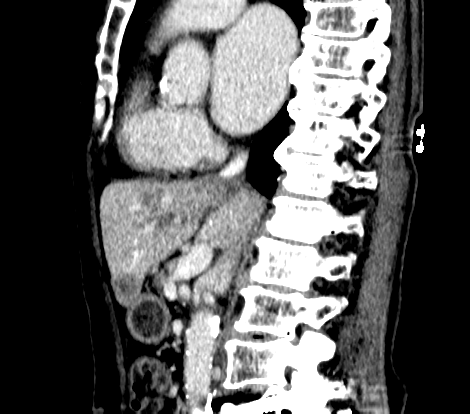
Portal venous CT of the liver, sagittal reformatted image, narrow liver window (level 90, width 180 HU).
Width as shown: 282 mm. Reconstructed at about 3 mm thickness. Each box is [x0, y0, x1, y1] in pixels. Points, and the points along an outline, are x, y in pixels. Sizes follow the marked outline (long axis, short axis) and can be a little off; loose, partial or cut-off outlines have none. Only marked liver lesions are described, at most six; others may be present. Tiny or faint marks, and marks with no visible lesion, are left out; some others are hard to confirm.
Description: Two focal liver lesions are marked on this plane. (1) Mildly hypoattenuating focal lesion in the left lobe, at (151, 197). Only its margin lies in this plane. (2) 1.4 x 1.3 cm round hypoattenuating focal lesion in the left lobe, within [115, 274, 137, 294]. Lesion 1's attenuation is about 95 HU; the adjacent liver is about 110 HU.
IMPRESSION: Multiple liver lesions in the left lobe.